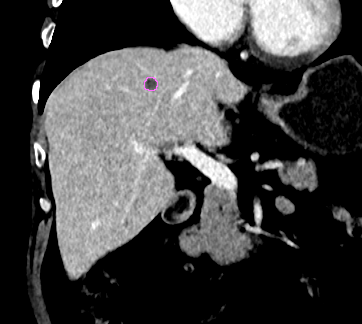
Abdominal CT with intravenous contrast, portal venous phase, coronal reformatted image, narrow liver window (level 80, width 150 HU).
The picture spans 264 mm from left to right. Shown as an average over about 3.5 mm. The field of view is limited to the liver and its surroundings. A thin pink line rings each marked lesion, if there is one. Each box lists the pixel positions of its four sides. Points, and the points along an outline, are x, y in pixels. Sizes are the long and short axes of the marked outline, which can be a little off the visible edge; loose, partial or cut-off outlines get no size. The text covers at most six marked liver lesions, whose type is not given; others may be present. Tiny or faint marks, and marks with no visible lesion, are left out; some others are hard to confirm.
On this image: There is a hypoattenuating focal lesion in the liver, measuring about 9 mm.
Impression: Hypoattenuating focal lesion in the liver, 9 mm on this plane.